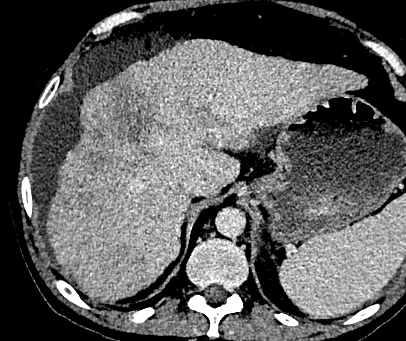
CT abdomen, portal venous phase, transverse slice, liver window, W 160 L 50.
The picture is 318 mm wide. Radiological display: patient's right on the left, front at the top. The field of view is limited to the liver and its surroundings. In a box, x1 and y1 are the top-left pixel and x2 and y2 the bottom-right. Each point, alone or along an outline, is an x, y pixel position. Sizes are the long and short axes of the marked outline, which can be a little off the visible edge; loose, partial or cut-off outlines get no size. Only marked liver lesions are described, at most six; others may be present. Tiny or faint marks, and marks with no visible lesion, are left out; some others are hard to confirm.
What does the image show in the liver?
A large mildly hypoattenuating lesion is seen in the liver.
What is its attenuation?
Its attenuation is about 55 HU; the adjacent liver is about 70 HU.
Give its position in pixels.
Location on the image: (121, 115).